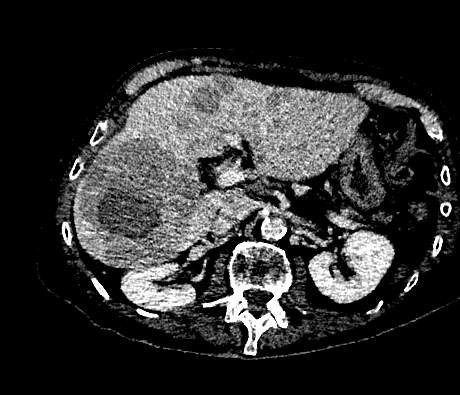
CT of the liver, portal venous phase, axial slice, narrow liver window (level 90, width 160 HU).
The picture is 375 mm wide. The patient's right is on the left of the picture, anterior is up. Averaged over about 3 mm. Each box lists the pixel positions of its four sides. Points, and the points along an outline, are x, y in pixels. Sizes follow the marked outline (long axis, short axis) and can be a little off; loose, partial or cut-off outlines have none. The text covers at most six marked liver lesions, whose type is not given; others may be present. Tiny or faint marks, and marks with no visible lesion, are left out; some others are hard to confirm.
Findings: There are at least four marked areas on this slice; they are parts of at least three liver lesions. (1) Large hypoattenuating mass, mostly in the right hepatic lobe, at (138, 191). (2) Lobulated hypoattenuating lesion mostly in the left hepatic lobe, 57 by 25 mm overall, outline (220, 80) (229, 81) (233, 88) (229, 93) (224, 94) (221, 97) (219, 108) (211, 114) (204, 115) (202, 121) (196, 126) (187, 130) (179, 129) (174, 122) (174, 118) (190, 108) (189, 102) (194, 90) (203, 84) (213, 84). (3a) Hypoattenuating part, in the left lobe, at (270, 104). It is larger on the slices above. (3b) Hypoattenuating part in the left lobe, at (254, 113). It is larger on the slices above. Lesion 1 measures about 80 HU against about 110 HU in the liver around it. It enhances unevenly, from about 40 to 110 HU.
Impression: Multiple liver lesions in both lobes. All are hypoattenuating to the liver.